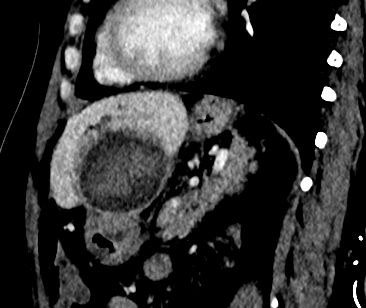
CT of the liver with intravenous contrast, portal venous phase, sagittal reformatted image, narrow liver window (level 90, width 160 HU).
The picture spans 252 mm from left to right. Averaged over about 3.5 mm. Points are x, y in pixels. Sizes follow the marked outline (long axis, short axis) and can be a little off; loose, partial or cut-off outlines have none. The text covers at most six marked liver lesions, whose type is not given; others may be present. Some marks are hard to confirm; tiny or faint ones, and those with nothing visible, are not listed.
A large poorly enhancing, hypoattenuating lesion is seen in the left liver lobe. Its attenuation is about 50 HU; the adjacent liver is about 110 HU. Position: (116, 172).